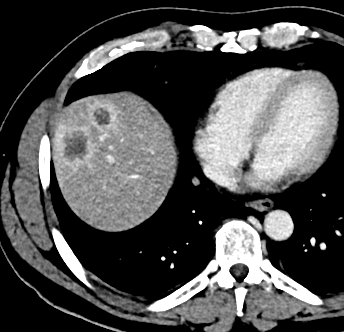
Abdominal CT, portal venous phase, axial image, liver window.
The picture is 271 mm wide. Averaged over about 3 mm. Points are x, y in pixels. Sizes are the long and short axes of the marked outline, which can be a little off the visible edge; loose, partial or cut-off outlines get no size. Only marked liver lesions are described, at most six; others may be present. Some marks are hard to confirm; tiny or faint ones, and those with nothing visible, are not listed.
Findings: Two marked liver lesions are seen on this slice. (1) 21 by 19 mm rounded hypoattenuating, poorly enhancing focal lesion in the right hepatic lobe, at (76, 144). (2) 14 by 12 mm round poorly enhancing, hypoattenuating focal lesion in the right hepatic lobe, at (102, 117). Lesion 1's attenuation is about 50 HU; the adjacent liver is about 105 HU.
Conclusion: Two liver lesions in the right lobe, the largest 2.1 cm on this slice.